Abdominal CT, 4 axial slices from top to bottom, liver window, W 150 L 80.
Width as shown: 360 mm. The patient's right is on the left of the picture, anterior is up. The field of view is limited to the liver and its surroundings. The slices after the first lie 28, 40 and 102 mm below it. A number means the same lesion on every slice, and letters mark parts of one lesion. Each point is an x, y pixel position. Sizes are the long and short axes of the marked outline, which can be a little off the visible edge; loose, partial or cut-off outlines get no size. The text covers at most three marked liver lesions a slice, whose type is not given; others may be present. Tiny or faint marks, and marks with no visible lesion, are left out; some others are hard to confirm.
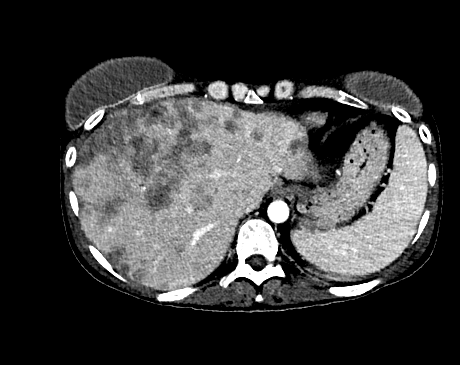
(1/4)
There are at least seven marked areas on this slice; they are parts of at least five liver lesions. (1a) Hypoattenuating part, 110 by 83 mm overall, mostly in the right hepatic lobe, at (163, 147). (1b) Hypoattenuating part, in the right hepatic lobe, at (106, 208). (2) 21 by 16 mm hypoattenuating lesion mostly in the right hepatic lobe, at (201, 200). Part 1a measures about 70 HU against about 100 HU in the liver around it. Its outline is notched, as when neighboring lesions touch.
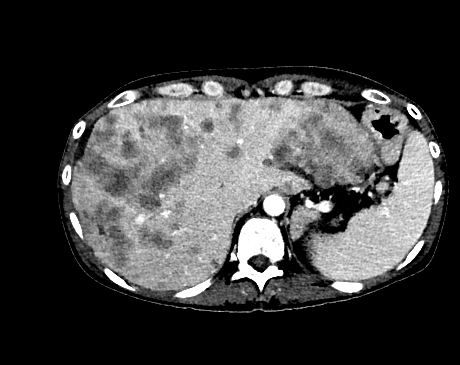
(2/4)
There are at least ten marked areas on this slice; they are parts of at least seven liver lesions. (1a) Hypoattenuating part, 91 by 75 mm, mainly in the right lobe, at (156, 158). (3) Large hypoattenuating lesion, mainly in the left lobe, at (329, 152). (1b) Lobulated hypoattenuating part in the right hepatic lobe, toward the back, 54 by 31 mm overall, at (106, 220). Part 1a is hypoattenuating to the liver parenchyma by about 30 HU (80 versus 110 HU).
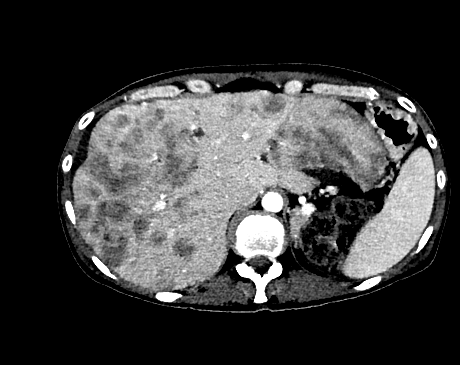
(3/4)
This slice shows at least six marked areas, which belong to at least five liver lesions. (1a) Large hypoattenuating part mainly in the right lobe, at (130, 160). (3) Large hypoattenuating lesion mainly in the left lobe, at (317, 146). (4) Round hypoattenuating lesion, 18 by 16 mm, in the right liver lobe, posteriorly, at (183, 247). Part 1a's attenuation is about 85 HU; the adjacent liver is about 105 HU. It is heterogeneous, ranging from about 55 to 110 HU.
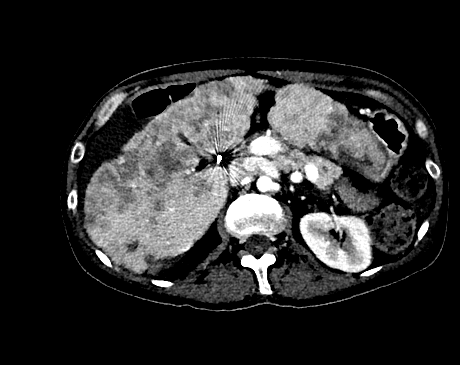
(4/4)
Four marked liver lesions are seen on this slice. (1) Large hypoattenuating lesion, mostly in the right hepatic lobe, at (158, 158). (3) Lobulated hypoattenuating mass, mainly in the left lobe, at (341, 128). This slice passes near its lower end. (5) Oval hypoattenuating lesion, 22 by 14 mm, mostly in the left hepatic lobe, at (225, 90). Lesion 1 measures about 85 HU against about 105 HU in the liver around it. It could be a cluster of lesions or two adjacent lesions that have merged.
IMPRESSION: More than 15 liver lesions are marked in the scan in both lobes.